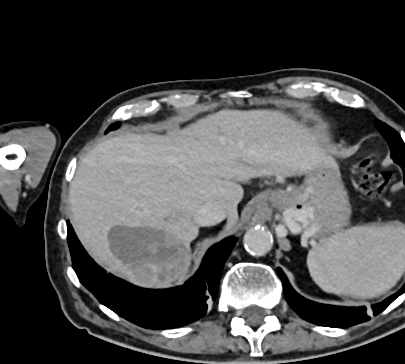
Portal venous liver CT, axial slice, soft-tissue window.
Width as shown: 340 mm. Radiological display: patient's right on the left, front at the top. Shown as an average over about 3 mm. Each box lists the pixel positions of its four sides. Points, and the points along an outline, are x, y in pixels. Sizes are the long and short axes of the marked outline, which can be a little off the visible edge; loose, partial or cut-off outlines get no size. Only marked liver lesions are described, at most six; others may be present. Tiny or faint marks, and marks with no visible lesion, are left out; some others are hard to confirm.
FINDINGS: An ovoid poorly enhancing, hypoattenuating mass lesion is seen in the right hepatic lobe; it measures about 72 x 45 mm on this slice. Its attenuation is about 45 HU; the adjacent liver is about 90 HU. Its outline runs through (116, 225) (124, 225) (128, 227) (145, 226) (151, 228) (163, 229) (174, 234) (182, 241) (187, 248) (188, 260) (186, 265) (182, 269) (164, 280) (160, 280) (156, 275) (152, 275) (147, 278) (137, 277) (127, 266) (123, 264) (112, 253) (110, 249) (108, 232) (113, 226).
Summary: Ovoid poorly enhancing, hypoattenuating mass lesion in the right hepatic lobe, 7.2 cm on this slice.